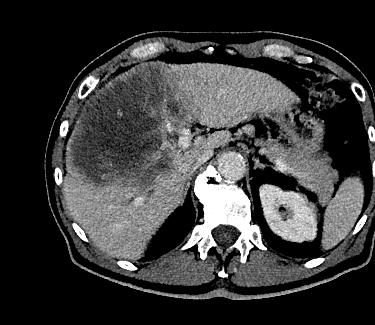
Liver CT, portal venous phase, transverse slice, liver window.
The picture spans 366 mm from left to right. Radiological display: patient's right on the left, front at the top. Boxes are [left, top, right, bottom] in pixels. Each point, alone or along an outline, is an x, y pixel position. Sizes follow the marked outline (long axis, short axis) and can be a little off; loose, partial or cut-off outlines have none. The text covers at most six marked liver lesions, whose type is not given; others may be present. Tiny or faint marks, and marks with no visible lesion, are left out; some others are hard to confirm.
Findings: This slice shows a hypoattenuating, poorly enhancing lesion mostly in the right hepatic lobe, about 136 x 104 mm. It measures about 40 HU against about 85 HU in the liver around it. Its outline runs through 152,64 161,64 176,74 178,89 191,99 191,115 186,121 175,123 165,112 161,114 161,147 170,150 172,168 155,179 149,192 117,183 95,186 71,162 70,144 80,120 89,103 114,82.
IMPRESSION: Hypoattenuating, poorly enhancing lesion mostly in the right hepatic lobe, 13.6 cm on this slice.